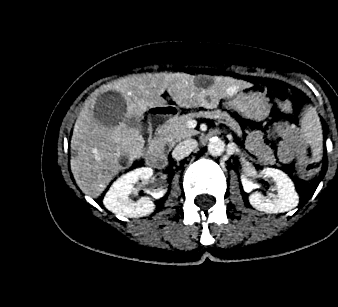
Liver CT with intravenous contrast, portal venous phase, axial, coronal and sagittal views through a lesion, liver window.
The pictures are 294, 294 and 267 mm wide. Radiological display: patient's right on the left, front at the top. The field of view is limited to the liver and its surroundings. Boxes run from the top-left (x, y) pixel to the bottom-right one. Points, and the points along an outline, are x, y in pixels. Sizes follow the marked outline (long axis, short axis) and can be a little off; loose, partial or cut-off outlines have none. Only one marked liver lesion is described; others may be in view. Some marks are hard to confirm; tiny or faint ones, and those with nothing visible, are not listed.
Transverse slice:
A poorly enhancing, hypoattenuating mass is seen in the right liver lobe, anteriorly; it measures about 44 x 33 mm on this slice. Its attenuation is about 50 HU; the adjacent liver is about 100 HU. Its edge follows 108,90 116,91 122,95 126,103 126,114 137,120 138,123 136,126 130,127 124,123 121,123 113,127 107,127 98,124 93,119 91,115 91,108 95,101 96,96 100,92.
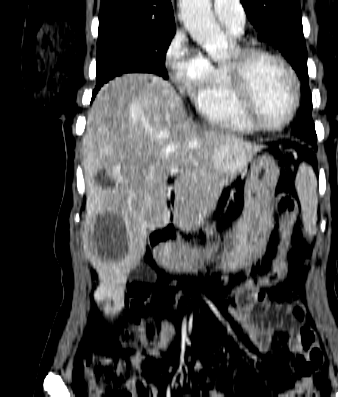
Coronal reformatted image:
46 x 34 mm. Outline: 104,211 109,211 110,214 119,214 125,224 128,248 127,254 120,261 102,261 101,258 97,258 91,248 89,238 93,230 94,217 96,214 103,214.
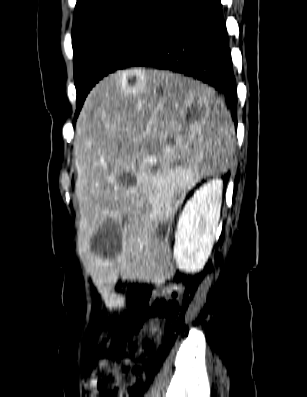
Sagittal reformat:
42 x 28 mm. Its outline runs through 108,217 126,217 126,223 121,238 121,251 119,252 119,254 115,255 115,258 101,258 101,255 94,254 91,248 91,242 92,238 94,237 95,231 97,230 97,228 100,227 100,224 103,224 104,221 108,220.
Summary: The lesion is 4.4 x 3.7 x 4.5 cm in extent (transverse x anteroposterior x craniocaudal), about 30 mL.